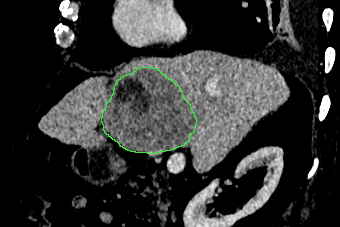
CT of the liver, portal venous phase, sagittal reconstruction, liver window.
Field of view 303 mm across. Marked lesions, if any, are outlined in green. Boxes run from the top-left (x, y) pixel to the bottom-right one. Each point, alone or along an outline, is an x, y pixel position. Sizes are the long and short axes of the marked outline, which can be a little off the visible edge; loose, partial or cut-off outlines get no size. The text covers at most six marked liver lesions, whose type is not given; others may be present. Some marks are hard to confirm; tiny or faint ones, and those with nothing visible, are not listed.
- Findings: A hypoattenuating mass is seen in the liver; it measures about 8.4 x 7.6 cm on this plane.
- Appearance: It measures about 75 HU against about 100 HU in the liver around it. It is partially enhancing, ranging from about 35 to 95 HU.
- Impression: Hypoattenuating mass in the liver, up to 8.4 cm here.